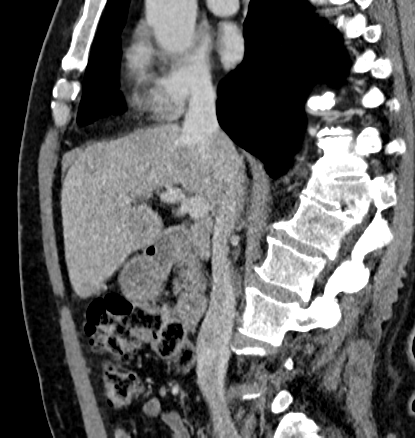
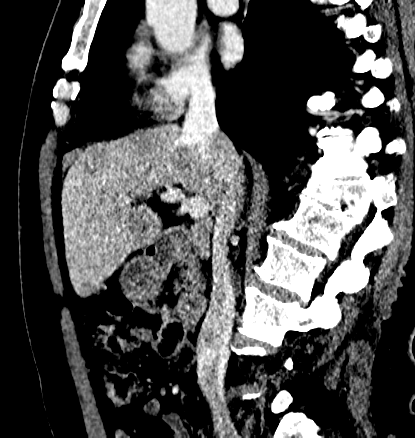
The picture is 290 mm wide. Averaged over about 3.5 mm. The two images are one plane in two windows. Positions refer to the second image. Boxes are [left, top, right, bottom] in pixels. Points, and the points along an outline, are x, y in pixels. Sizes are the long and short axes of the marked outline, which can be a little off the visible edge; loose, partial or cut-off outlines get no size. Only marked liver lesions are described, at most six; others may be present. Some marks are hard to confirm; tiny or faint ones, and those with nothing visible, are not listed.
Portal venous CT of the liver, sagittal reformat, shown in an abdominal window and a narrow liver window.
Hypoattenuating lesion in the left liver lobe, about 1.9 x 1.6 cm. Its attenuation is about 75 HU; the adjacent liver is about 95 HU. It lies within [129, 212, 151, 236].